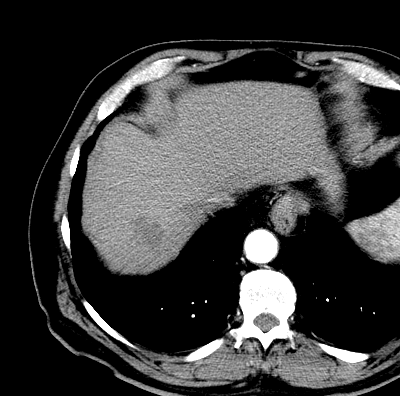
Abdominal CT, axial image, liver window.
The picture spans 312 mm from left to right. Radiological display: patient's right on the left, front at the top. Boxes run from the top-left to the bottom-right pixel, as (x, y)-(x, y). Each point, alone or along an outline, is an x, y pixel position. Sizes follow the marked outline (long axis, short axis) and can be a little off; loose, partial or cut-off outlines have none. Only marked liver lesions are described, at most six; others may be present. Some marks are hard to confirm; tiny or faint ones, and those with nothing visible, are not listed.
- Findings: Mildly hypoattenuating lesion in the right liver lobe.
- Appearance: It is hypoattenuating to the liver parenchyma by about 15 HU (45 versus 60 HU).
- Position: (145, 226).
- Impression: Mildly hypoattenuating lesion in the right liver lobe.